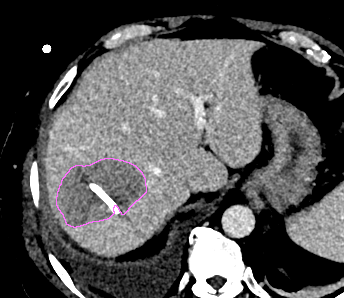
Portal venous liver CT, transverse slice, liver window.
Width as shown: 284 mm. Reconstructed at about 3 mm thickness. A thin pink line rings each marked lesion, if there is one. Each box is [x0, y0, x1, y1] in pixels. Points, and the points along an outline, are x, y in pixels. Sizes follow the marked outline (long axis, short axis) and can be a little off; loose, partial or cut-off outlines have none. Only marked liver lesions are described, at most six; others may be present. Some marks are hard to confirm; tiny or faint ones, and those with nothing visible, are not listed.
Oval heterogeneous mass lesion in the right liver lobe, about 75 by 47 mm. A markedly hyperattenuating focus of over 1000 HU lies within it at (95, 188).